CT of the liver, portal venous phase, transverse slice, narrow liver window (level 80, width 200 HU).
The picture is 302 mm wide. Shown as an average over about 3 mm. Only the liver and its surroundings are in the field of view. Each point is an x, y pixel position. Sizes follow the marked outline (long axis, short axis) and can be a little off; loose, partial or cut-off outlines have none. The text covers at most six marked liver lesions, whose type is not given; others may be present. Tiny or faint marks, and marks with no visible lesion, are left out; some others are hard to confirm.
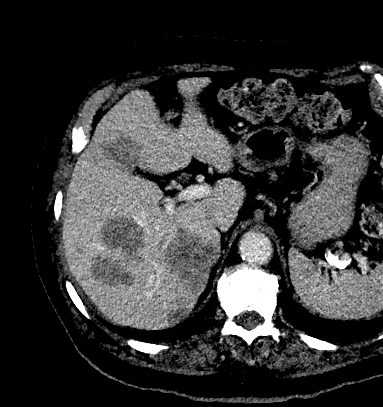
FINDINGS: There are three marked areas on this slice; they are parts of two liver lesions. (1a) Large hypoattenuating, poorly enhancing part, mostly in the right hepatic lobe, subcapsular, at (189, 258). (1b) Hypoattenuating part, 57 by 37 mm, in the right lobe, at (123, 240). (2) 30 by 25 mm hypoattenuating lesion in the right hepatic lobe, toward the front, at (121, 150). Part 1a measures about 60 HU against about 95 HU in the liver around it. Its outline is notched, as when neighboring lesions touch.
IMPRESSION: Multiple liver lesions in the right lobe. All are hypoattenuating to the liver.